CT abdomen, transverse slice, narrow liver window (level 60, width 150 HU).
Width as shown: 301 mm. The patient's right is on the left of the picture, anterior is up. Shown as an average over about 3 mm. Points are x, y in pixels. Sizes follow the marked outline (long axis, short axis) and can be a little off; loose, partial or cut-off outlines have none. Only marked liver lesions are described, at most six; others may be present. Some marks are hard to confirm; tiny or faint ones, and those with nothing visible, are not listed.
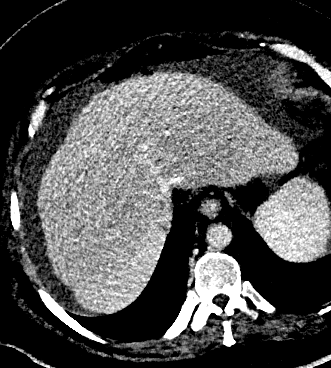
Findings: No focal liver lesion is marked on this slice.